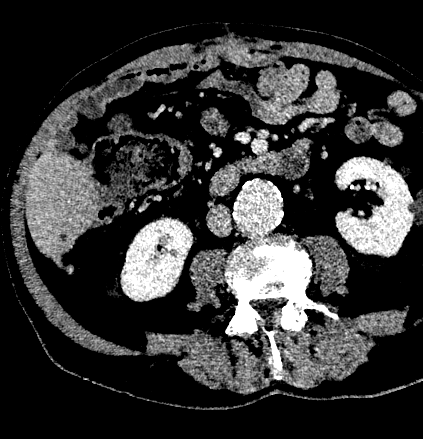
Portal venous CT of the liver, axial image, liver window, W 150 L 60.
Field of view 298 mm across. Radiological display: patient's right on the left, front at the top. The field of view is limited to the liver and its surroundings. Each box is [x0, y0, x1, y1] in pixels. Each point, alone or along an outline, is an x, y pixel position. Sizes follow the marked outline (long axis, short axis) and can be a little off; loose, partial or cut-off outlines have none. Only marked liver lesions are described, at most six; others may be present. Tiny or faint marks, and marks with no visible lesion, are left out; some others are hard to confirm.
{"findings": "This slice shows a hypoattenuating focal lesion in the right lobe, about 6 mm. At this size it is too small to characterize.", "position": "It lies within [60, 234, 67, 241].", "impression": "Hypoattenuating focal lesion in the right lobe, 6 mm on this slice."}